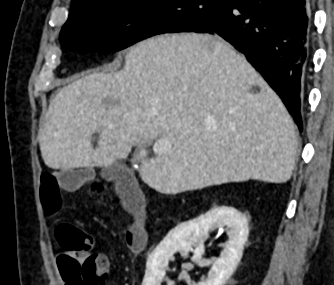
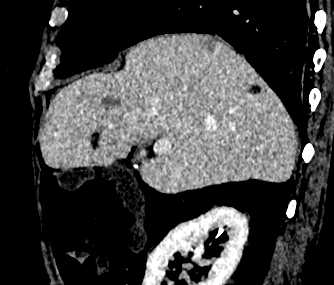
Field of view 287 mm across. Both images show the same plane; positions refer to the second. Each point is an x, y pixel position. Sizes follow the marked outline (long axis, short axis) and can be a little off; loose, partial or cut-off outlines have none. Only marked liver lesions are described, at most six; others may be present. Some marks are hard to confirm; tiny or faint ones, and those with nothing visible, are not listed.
Abdominal CT, sagittal reformat, shown in an abdominal window and a narrow liver window.
Description: Three focal liver lesions are marked on this plane. (1) Hypoattenuating focal lesion, 1.6 x 1.3 cm, in the liver, at (109, 103). (2) Hypoattenuating focal lesion, 1.2 x 1.0 cm, in the right lobe, at (209, 44). (3) 0.9 x 0.7 cm hypoattenuating lesion in the right hepatic lobe, posteriorly, at (255, 89). Lesion 3 is too small to characterize. Lesion 1's attenuation is about 65 HU; the adjacent liver is about 105 HU.
IMPRESSION: Three liver lesions, the largest 1.6 cm on this plane. All are hypoattenuating to the liver.